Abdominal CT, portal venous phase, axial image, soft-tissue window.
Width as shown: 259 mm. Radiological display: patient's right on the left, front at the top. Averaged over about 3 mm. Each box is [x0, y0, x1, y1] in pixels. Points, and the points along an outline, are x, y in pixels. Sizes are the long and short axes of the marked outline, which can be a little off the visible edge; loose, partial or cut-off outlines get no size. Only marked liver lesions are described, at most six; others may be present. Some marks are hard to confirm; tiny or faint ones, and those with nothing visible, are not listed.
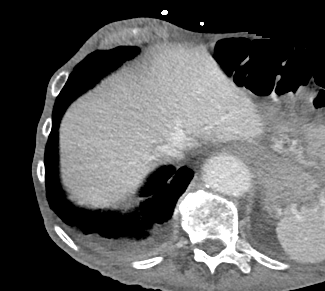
Description: This slice shows a hypoattenuating lesion in the left hepatic lobe, about 0.3 cm. At this size it is too small to characterize. Location on the image: [226, 111, 228, 113].
Impression: Hypoattenuating lesion, 3 mm, in the left hepatic lobe.